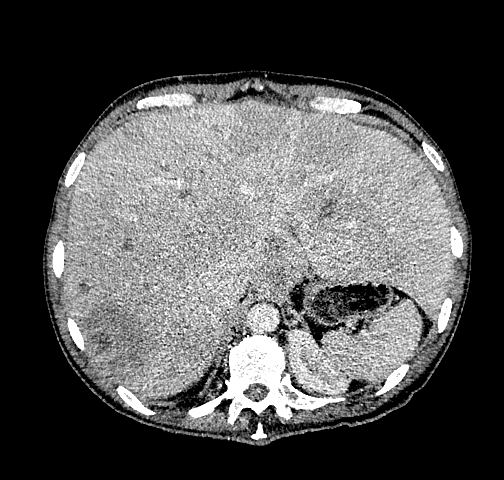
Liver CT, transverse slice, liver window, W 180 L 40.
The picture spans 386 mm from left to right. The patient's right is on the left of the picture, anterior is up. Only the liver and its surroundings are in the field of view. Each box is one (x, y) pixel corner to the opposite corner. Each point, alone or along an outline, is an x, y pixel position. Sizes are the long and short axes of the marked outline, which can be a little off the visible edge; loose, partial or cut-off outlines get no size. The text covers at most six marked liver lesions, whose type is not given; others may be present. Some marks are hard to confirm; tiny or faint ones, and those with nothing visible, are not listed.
This slice shows at least seven marked areas, which belong to at least six liver lesions. (1) 57 by 43 mm oval hypoattenuating lesion in the right lobe, toward the back, outline 106,300 129,307 137,321 149,334 151,340 150,347 141,364 136,366 110,368 106,364 104,355 101,353 97,353 90,346 88,342 88,334 82,328 81,321 95,306. (2a) Large mildly hypoattenuating part in the left lobe, at (330, 206). (3) Mildly hypoattenuating lesion, in the liver, at (278, 268). (4) Almost isoattenuating mass in the left liver lobe, at (256, 130). (5) 11 by 9 mm round hypoattenuating lesion in the right lobe, outline 127,237 132,240 133,246 130,250 125,250 122,247 123,241. (6) 9 mm hypoattenuating lesion in the right lobe, outline 83,282 89,288 86,292 81,292 79,288 79,285. Lesion 6 is too small to characterize. Lesion 1's attenuation is about 40 HU; the adjacent liver is about 60 HU.